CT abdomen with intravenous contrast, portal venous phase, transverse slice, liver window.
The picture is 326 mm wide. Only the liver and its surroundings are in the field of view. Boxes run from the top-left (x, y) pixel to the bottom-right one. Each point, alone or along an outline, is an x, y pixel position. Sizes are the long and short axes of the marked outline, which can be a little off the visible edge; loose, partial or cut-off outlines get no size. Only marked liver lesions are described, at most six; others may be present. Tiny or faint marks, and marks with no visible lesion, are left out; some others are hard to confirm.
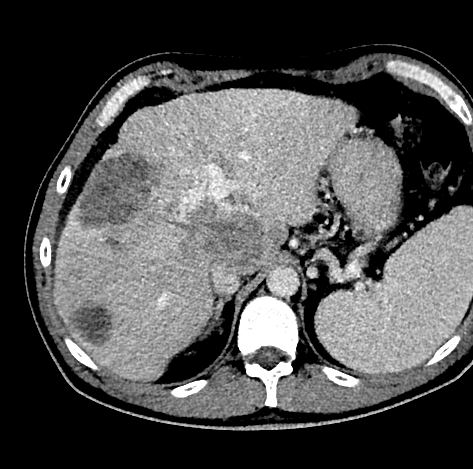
{"findings": "This slice shows at least four marked areas, which belong to at least two liver lesions. (1a) 6.6 x 4.4 cm ovoid poorly enhancing, hypoattenuating part in the right liver lobe, outline 128,151 135,151 139,153 150,163 157,165 160,170 159,181 151,187 144,207 127,224 118,230 113,230 107,226 84,224 80,219 79,203 95,168 106,158 116,157. (1b) Large hypoattenuating part in the liver, at (239, 241). (2) Poorly enhancing, hypoattenuating lesion, 3.1 x 2.6 cm, in the right liver lobe, outline 85,305 101,306 110,315 111,328 109,331 109,337 100,344 94,344 83,339 73,329 70,323 70,317 72,313 76,309. (1c) 0.7 x 0.5 cm hypoattenuating part in the right liver lobe, within (109, 237) to (118, 245).", "appearance": "Part 1a's attenuation is about 45 HU; the adjacent liver is about 85 HU.", "impression": "Multiple liver lesions. All are hypoattenuating to the liver."}